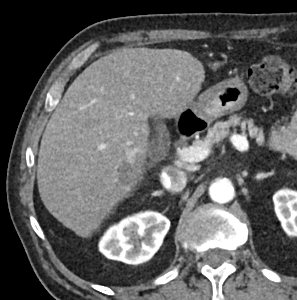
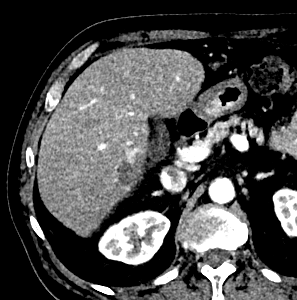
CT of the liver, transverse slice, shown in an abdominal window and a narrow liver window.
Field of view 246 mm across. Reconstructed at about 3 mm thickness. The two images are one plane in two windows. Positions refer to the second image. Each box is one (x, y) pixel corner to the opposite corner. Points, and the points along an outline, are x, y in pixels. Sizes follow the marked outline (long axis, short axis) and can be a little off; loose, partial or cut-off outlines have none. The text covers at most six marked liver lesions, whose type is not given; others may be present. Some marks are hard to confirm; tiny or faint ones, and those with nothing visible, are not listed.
- Findings: This slice shows a hypoattenuating focal lesion in the right liver lobe. It is larger on the slices above.
- Appearance: Its attenuation is about 40 HU; the adjacent liver is about 70 HU.
- Position: (127, 171).
- Impression: Hypoattenuating focal lesion in the right liver lobe on this slice.